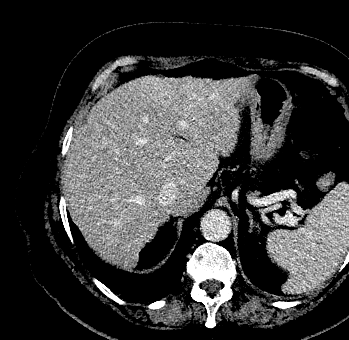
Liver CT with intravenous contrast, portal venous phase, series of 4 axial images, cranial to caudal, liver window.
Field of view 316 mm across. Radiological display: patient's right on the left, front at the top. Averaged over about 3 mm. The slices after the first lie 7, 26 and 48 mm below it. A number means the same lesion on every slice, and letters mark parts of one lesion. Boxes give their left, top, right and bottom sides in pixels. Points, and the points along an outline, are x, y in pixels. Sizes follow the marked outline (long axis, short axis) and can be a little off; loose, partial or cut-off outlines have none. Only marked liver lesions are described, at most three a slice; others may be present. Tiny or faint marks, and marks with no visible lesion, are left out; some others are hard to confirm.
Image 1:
(1) A hypoattenuating lesion is seen in the right hepatic lobe, toward the front. It lies at (82, 119).
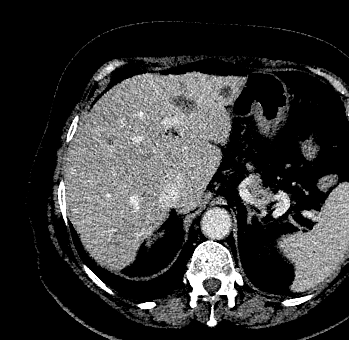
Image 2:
Three marked liver lesions are seen on this slice. (2) Hypoattenuating, poorly enhancing focal lesion in the left hepatic lobe, at (182, 101). This slice passes near its upper end. (3) Round hypoattenuating lesion, 1.1 x 1.0 cm, in the left liver lobe, within left=220, top=86, right=231, bottom=97. (4) Hypoattenuating lesion, 0.5 cm, in the right liver lobe, within left=107, top=139, right=112, bottom=143. Lesion 4 is too small to characterize. Lesion 2's attenuation is about 35 HU; the adjacent liver is about 80 HU.
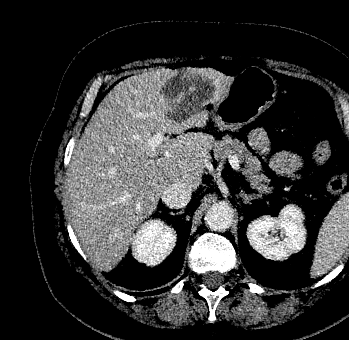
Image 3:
(2) This slice shows a hypoattenuating lesion in the left hepatic lobe, about 5.2 x 4.2 cm. It is hypoattenuating to the liver parenchyma by about 45 HU (30 versus 75 HU). Position: left=161, top=69, right=214, bottom=122.
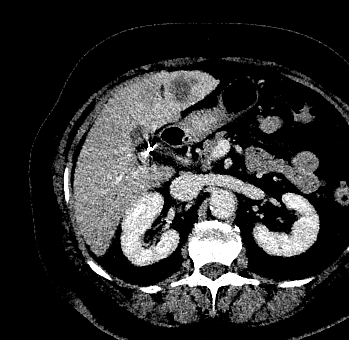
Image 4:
Two focal liver lesions are marked on this slice. (2) Hypoattenuating, poorly enhancing lesion in the left liver lobe, at (182, 87). (5) Round hypoattenuating lesion, 1.7 x 1.4 cm, in the liver, within left=130, top=126, right=146, bottom=143. Lesion 2's attenuation is about 45 HU; the adjacent liver is about 85 HU.
IMPRESSION: Five marked liver lesions are seen on these slices in both lobes.